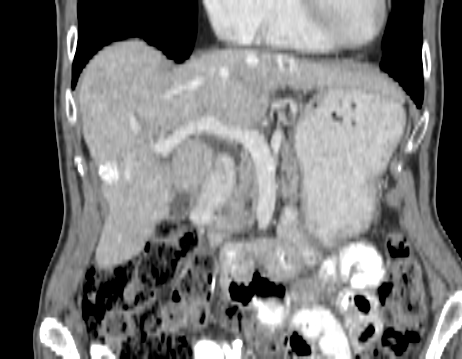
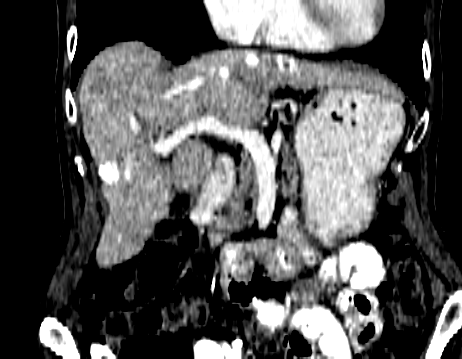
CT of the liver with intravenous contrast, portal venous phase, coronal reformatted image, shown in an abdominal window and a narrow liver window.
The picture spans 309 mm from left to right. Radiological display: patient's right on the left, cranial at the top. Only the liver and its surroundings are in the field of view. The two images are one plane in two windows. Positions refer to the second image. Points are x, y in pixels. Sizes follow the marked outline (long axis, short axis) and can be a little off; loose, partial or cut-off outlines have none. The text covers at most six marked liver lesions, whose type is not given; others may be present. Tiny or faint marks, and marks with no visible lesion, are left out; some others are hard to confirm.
On this image: Hyperattenuating lesion in the right hepatic lobe, about 16 by 13 mm. It is hyperattenuating to the liver parenchyma by about 105 HU (230 versus 125 HU).
Impression: Hyperattenuating lesion, 1.6 cm, in the right hepatic lobe.